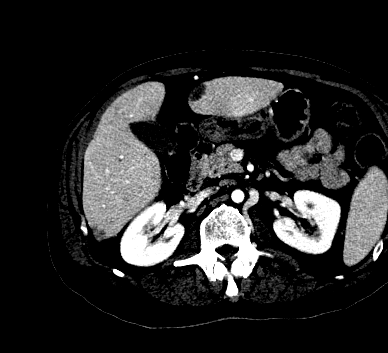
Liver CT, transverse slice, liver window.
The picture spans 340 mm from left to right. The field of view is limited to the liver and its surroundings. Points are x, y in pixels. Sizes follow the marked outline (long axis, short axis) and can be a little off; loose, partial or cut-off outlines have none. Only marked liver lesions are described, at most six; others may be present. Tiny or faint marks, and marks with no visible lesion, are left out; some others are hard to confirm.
On this image: This slice shows two marked liver lesions. (1) Hypoattenuating lesion, 16 by 9 mm, in the left hepatic lobe, subcapsular, at (199, 91). (2) Hypoattenuating lesion, in the right liver lobe, at (99, 234). It is larger on the slices above. Lesion 1's attenuation is about 35 HU; the adjacent liver is about 125 HU.
Summary: Two liver lesions in both lobes on this slice.